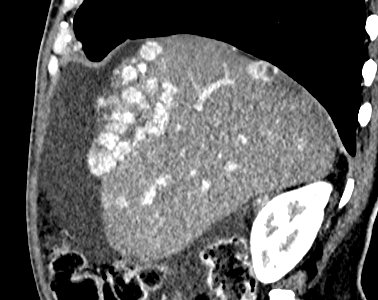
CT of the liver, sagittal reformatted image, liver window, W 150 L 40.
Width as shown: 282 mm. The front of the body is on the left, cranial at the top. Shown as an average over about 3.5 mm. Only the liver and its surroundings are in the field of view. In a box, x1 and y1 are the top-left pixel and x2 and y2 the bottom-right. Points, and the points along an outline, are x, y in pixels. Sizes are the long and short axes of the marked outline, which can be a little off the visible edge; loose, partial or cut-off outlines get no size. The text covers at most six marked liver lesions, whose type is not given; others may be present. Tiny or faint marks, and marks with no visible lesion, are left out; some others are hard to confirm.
There are at least three marked areas on this plane; they are parts of at least two liver lesions. (1a) Large hyperattenuating part in the liver, at (140, 122). (2) Ovoid hyperattenuating lesion in the right hepatic lobe, posteriorly, at (260, 72). This plane passes near its edge. (1b) Hyperattenuating part, in the right hepatic lobe, toward the front, at (116, 203). Part 1a's attenuation is about 70 HU; the adjacent liver is about 50 HU. It is heterogeneous, ranging from about 40 to 110 HU. It could be a cluster of lesions or two adjacent lesions that have merged.